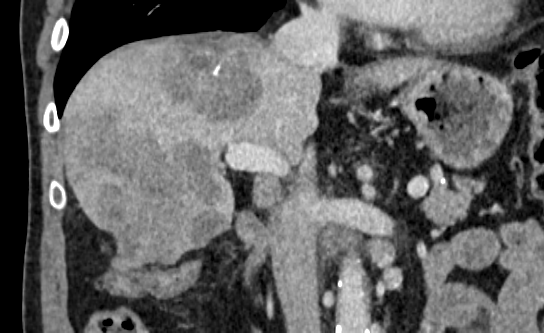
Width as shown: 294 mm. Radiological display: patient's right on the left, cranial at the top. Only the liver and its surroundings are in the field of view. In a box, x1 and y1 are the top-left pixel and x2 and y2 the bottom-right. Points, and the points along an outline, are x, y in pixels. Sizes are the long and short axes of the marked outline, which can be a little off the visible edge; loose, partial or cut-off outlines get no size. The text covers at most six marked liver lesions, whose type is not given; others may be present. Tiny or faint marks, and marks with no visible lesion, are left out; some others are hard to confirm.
CT abdomen with intravenous contrast, portal venous phase, coronal reformat, abdominal window (level 50, width 350 HU).
Findings: Two focal liver lesions are marked on this plane. (1) Lobulated hypoattenuating mass lesion in the right lobe, abutting the liver capsule, 103 x 74 mm overall, within x1=70 y1=111 x2=228 y2=262. (2) Rounded hypoattenuating lesion, 59 x 50 mm, in the liver, subcapsular, within x1=160 y1=33 x2=261 y2=123. Lesion 1 is hypoattenuating to the liver parenchyma by about 35 HU (65 versus 100 HU). It shows heterogeneous contrast enhancement, from about 40 to 90 HU. It could be a cluster of lesions or two adjacent lesions that have merged.
IMPRESSION: Two liver lesions, the largest 10.3 cm on this plane.